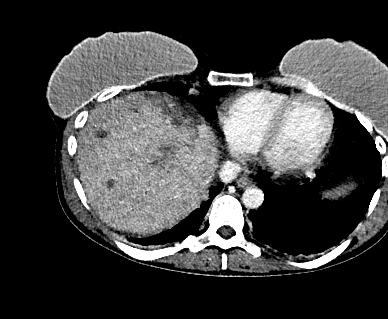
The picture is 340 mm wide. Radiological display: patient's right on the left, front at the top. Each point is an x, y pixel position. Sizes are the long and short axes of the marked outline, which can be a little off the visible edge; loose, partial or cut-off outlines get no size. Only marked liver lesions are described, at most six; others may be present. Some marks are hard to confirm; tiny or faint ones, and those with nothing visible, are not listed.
Portal venous abdominal CT, axial image, liver window.
On this image: Four focal liver lesions are marked on this slice. (1) Hypoattenuating, poorly enhancing lesion, in the liver, subcapsular, at (180, 115). This slice passes near its upper end. (2) Hypoattenuating focal lesion, mostly in the right hepatic lobe, at (162, 159). (3) 1.1 x 0.9 cm hypoattenuating focal lesion in the right liver lobe, at (101, 134). (4) Hypoattenuating focal lesion, 0.8 cm, in the right lobe, at (110, 183). Lesion 4 is too small to characterize. Lesion 1 measures about 45 HU against about 85 HU in the liver around it.
Conclusion: Multiple liver lesions. All are hypoattenuating to the liver.